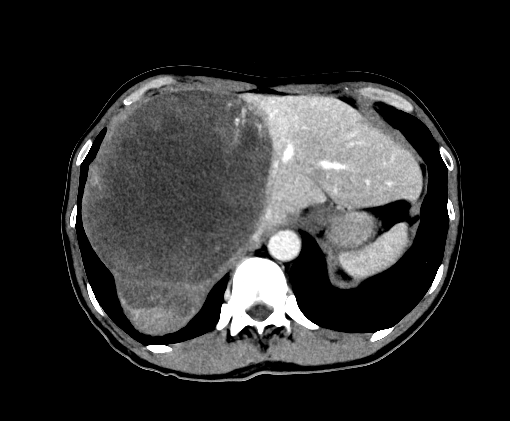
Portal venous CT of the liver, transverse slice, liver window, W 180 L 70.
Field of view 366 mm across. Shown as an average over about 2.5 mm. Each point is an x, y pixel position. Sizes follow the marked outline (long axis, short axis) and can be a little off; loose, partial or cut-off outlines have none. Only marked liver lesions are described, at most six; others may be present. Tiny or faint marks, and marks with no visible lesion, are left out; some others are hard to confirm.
On this image: This slice shows a large hypoattenuating, poorly enhancing mass lesion in the liver. It is hypoattenuating to the liver parenchyma by about 55 HU (35 versus 90 HU). Location on the image: (182, 184).
Impression: Large hypoattenuating, poorly enhancing mass lesion in the liver on this slice.